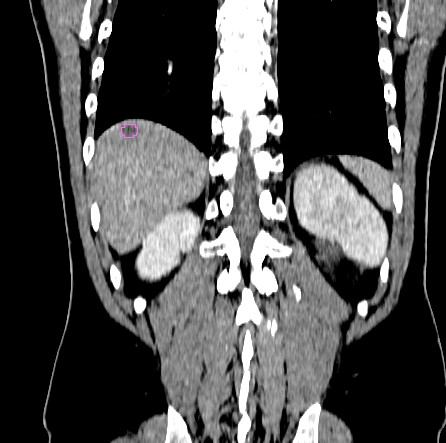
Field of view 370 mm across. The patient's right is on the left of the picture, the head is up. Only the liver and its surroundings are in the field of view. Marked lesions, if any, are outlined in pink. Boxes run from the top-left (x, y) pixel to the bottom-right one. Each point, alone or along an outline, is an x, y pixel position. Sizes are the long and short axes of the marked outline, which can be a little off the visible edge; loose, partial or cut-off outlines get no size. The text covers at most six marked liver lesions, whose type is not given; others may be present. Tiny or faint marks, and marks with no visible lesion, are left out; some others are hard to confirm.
Portal venous liver CT, coronal reformatted image, liver window, W 200 L 50.
Findings: A hypoattenuating lesion is seen in the right liver lobe; it measures about 13 x 10 mm on this plane. It is hypoattenuating to the liver parenchyma by about 40 HU (25 versus 65 HU).
Impression: Hypoattenuating lesion in the right liver lobe, 1.3 cm on this plane.